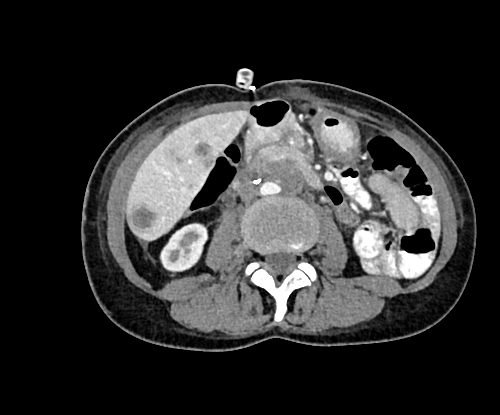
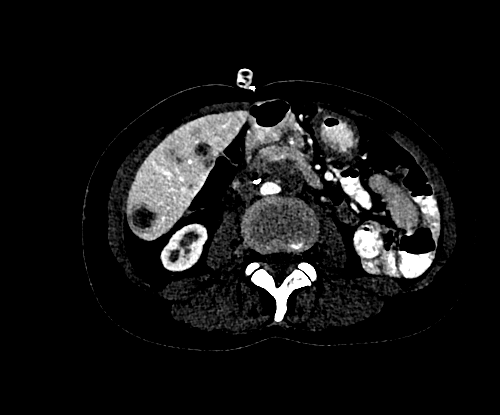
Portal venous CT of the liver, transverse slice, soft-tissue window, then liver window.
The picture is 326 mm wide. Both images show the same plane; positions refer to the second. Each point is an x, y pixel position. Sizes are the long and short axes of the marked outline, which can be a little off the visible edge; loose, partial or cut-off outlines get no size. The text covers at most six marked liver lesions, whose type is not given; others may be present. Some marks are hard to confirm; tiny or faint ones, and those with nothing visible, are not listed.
Findings: This slice shows two marked liver lesions. (1) 17 by 15 mm rounded hypoattenuating, poorly enhancing focal lesion in the right hepatic lobe, at (142, 218). (2) 16 by 10 mm ovoid hypoattenuating lesion in the right lobe, toward the front, at (203, 150). Lesion 1's attenuation is about 50 HU; the adjacent liver is about 145 HU.
IMPRESSION: Two liver lesions in the right lobe, the largest 1.7 cm on this slice.